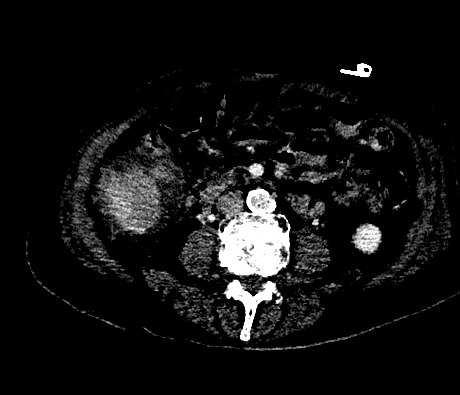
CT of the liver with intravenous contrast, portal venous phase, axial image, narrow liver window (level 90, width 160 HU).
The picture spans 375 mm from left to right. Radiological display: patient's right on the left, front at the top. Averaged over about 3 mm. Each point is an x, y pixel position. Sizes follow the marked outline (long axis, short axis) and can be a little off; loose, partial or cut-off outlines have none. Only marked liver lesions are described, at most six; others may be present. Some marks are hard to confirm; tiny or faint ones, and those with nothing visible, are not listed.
FINDINGS: Large lesion in the right lobe. It is larger on the slices above. It enhances only in part, measuring from about 15 to 105 HU. Location on the image: (138, 186).
IMPRESSION: Large lesion in the right lobe.